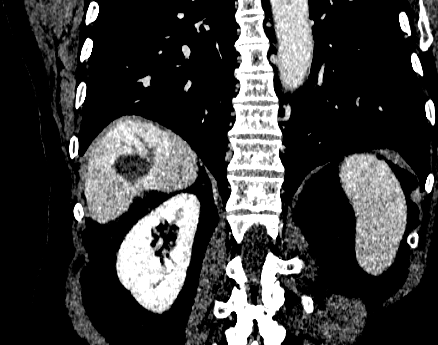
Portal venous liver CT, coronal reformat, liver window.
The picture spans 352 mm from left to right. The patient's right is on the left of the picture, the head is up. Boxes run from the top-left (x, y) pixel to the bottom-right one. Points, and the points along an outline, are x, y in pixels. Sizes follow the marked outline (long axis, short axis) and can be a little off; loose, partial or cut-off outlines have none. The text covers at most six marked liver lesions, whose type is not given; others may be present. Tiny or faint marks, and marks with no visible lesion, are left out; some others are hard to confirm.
On this image: A hypoattenuating lesion is seen in the right liver lobe; it measures about 3.0 x 2.3 cm on this plane. Its attenuation is about 35 HU; the adjacent liver is about 125 HU. It is well circumscribed. Outline: 130,153 143,154 144,156 149,158 151,162 151,166 145,175 140,176 135,180 127,180 126,178 120,175 115,167 115,162 118,157.
Summary: Hypoattenuating lesion in the right liver lobe, 3.0 cm on this plane.